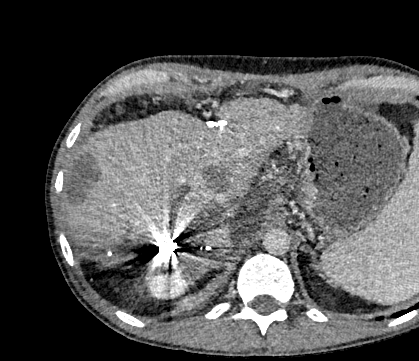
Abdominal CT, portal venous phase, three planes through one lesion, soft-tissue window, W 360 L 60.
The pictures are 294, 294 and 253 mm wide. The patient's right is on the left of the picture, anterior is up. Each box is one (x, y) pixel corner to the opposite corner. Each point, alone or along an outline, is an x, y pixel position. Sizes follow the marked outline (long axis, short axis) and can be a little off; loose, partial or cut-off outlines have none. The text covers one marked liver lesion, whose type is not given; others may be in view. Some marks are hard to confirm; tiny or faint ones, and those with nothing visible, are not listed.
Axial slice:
An oval hypoattenuating, poorly enhancing lesion is seen in the right lobe; it measures about 3.8 x 2.4 cm on this slice. It measures about 35 HU against about 95 HU in the liver around it. Its edge follows 83,153 89,153 95,159 100,172 99,179 83,201 70,203 64,197 70,178 66,171 69,168 69,162.
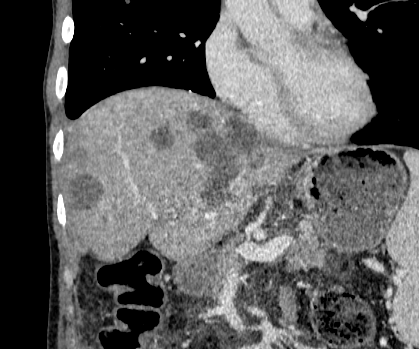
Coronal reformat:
2.9 x 2.6 cm. Its outline runs through 80,173 91,175 101,185 102,193 98,202 90,209 85,210 84,212 73,212 72,210 68,209 70,204 66,196 68,192 66,187 71,178 74,175.
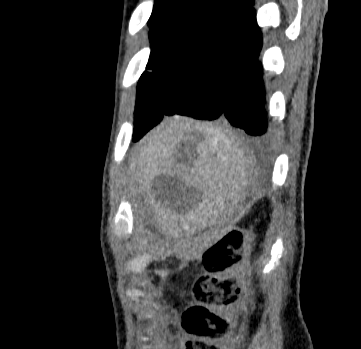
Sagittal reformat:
3.8 x 2.7 cm. Outline: 164,173 181,174 188,184 192,185 200,191 202,194 201,202 193,209 185,213 176,213 161,206 153,197 151,192 151,185 156,175.
IMPRESSION: The lesion spans 28 mm transverse, 38 mm anteroposterior and 29 mm craniocaudal, volume about 13 mL.